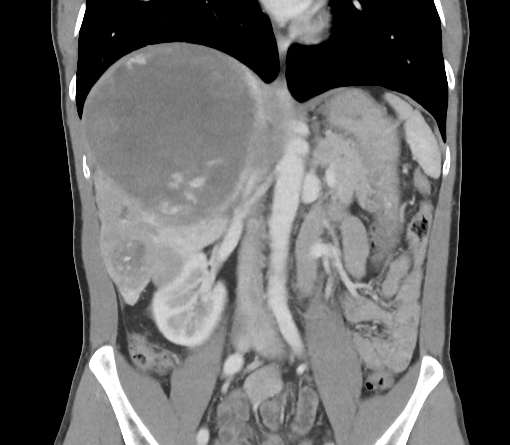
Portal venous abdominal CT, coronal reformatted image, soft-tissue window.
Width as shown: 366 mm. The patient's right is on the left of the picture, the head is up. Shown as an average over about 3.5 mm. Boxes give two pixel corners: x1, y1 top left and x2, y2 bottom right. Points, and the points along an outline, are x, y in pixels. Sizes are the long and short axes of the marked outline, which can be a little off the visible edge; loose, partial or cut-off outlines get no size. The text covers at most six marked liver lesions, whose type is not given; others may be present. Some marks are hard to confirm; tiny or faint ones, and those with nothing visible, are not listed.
Two focal liver lesions are marked on this plane. (1) Large poorly enhancing, hypoattenuating lesion, mainly in the right lobe, subcapsular, at (173, 128). (2) 54 by 37 mm lesion in the right liver lobe, outline 127,239 140,240 145,242 150,241 159,245 168,245 169,247 176,250 183,261 179,275 171,284 167,286 160,286 155,281 150,279 139,288 126,289 122,287 110,266 109,256 110,251 114,245 121,240. Lesion 1's attenuation is about 45 HU; the adjacent liver is about 95 HU.